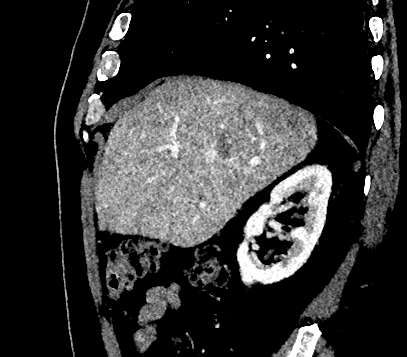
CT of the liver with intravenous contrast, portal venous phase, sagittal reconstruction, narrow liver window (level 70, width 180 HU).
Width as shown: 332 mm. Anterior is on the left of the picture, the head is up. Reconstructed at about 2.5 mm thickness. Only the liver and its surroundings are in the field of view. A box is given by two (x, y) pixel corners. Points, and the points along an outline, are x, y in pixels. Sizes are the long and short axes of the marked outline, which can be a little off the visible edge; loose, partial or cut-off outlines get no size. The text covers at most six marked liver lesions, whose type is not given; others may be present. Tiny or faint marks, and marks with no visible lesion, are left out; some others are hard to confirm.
- Findings: A hypoattenuating lesion is seen in the right lobe.
- Position: (224, 152).
- Impression: Hypoattenuating lesion in the right lobe on this plane.